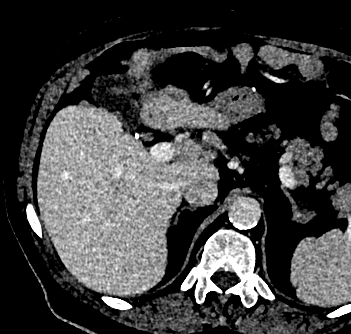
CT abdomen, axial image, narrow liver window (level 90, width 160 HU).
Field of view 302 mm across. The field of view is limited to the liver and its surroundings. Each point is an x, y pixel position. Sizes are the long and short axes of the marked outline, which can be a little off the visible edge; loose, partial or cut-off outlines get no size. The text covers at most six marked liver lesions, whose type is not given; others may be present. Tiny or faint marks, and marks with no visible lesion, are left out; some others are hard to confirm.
Findings: An oval hypoattenuating lesion is seen in the left liver lobe; it measures about 1.4 x 0.8 cm on this slice. It is hypoattenuating to the liver parenchyma by about 35 HU (65 versus 100 HU). Location on the image: (175, 96).
Impression: Oval hypoattenuating lesion, 1.4 cm, in the left liver lobe.